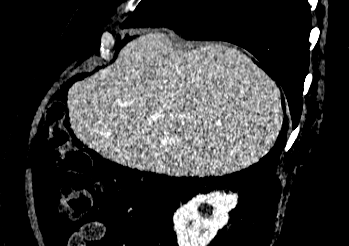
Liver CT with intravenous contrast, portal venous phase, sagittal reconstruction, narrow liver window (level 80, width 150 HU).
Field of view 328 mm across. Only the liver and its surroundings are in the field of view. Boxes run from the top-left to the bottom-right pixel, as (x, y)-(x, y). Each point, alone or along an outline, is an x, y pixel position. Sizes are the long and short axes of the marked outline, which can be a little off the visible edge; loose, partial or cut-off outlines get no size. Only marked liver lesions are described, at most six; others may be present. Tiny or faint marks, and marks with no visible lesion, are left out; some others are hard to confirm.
No focal liver lesion is marked on this plane. The liver measures about 100 HU.